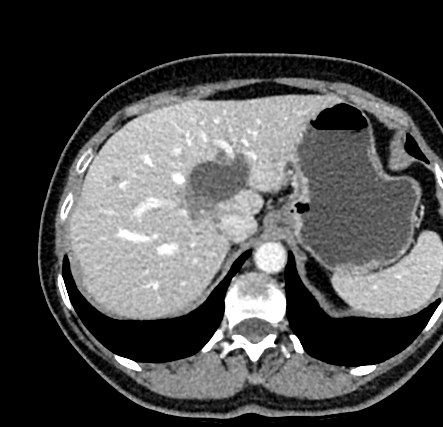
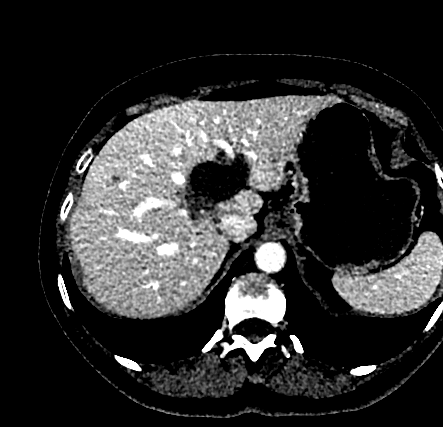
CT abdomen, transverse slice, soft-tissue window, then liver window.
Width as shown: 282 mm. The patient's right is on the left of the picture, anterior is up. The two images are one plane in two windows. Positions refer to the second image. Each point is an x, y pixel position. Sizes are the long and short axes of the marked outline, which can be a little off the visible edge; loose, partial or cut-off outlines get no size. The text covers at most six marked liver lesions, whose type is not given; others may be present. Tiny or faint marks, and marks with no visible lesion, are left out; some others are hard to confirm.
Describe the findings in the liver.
There is a hypoattenuating lesion in the liver, measuring about 5.2 x 3.2 cm.
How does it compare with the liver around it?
It measures about 25 HU against about 135 HU in the liver around it. It is heterogeneous, ranging from about 0 to 80 HU. It is well defined.